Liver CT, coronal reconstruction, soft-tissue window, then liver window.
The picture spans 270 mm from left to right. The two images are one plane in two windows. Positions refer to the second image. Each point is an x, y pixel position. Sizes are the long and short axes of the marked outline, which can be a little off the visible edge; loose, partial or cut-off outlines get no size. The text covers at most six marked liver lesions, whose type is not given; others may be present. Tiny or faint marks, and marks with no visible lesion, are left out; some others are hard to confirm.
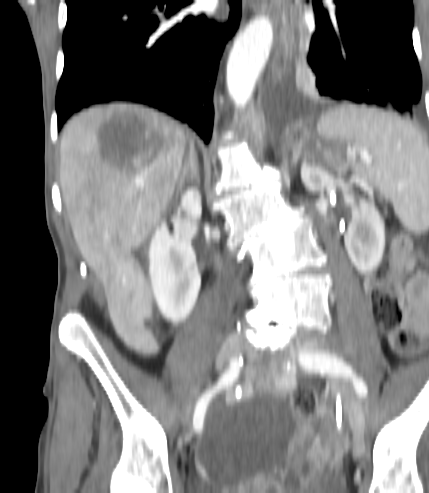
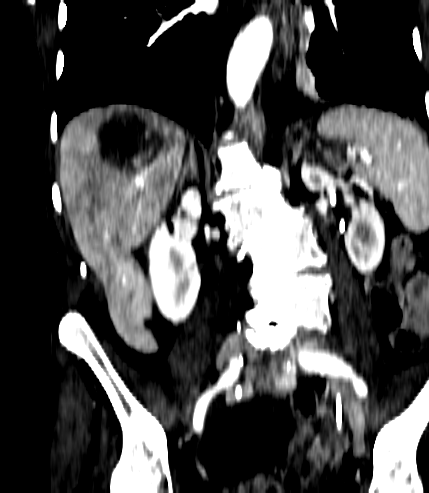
Hypoattenuating mass in the right liver lobe, about 42 by 38 mm. Its attenuation is about 45 HU; the adjacent liver is about 115 HU. It is heterogeneous, ranging from about 25 to 90 HU.